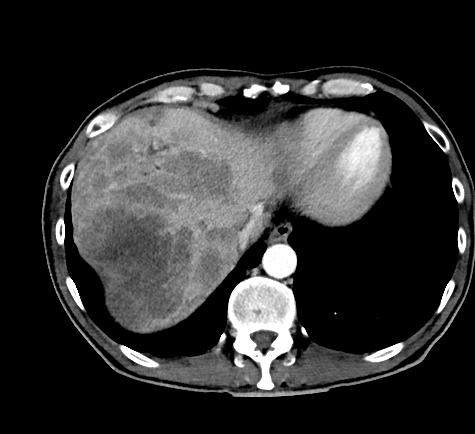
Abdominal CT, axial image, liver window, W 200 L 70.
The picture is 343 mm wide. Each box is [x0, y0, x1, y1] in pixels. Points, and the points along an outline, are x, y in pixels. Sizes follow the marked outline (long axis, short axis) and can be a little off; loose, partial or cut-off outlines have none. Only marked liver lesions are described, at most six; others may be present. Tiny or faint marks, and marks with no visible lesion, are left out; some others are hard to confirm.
This slice shows at least five marked areas, which belong to at least three liver lesions. (1a) Large hypoattenuating part mostly in the right hepatic lobe, at (146, 261). (1b) 2.4 x 1.7 cm ovoid hypoattenuating part in the liver, outline 209,251 214,251 218,254 221,260 221,272 215,280 204,282 198,276 197,270 201,258. (1c) Hypoattenuating part, in the liver, at (219, 234). (2) Hypoattenuating lesion, in the left liver lobe, at (281, 177). (3) Hypoattenuating focal lesion in the liver, at (154, 116). Part 1a measures about 55 HU against about 85 HU in the liver around it. Its attenuation is heterogeneous, from about 30 to 80 HU. It could be a cluster of lesions or two adjacent lesions that have merged.